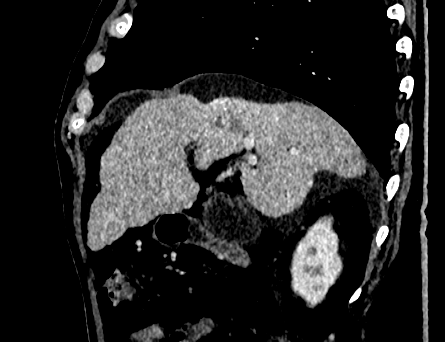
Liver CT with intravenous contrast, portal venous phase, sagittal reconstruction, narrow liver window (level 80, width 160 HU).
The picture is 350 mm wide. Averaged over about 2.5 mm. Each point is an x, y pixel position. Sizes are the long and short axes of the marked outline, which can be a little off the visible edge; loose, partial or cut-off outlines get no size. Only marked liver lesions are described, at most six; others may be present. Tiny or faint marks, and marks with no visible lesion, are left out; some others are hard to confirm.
There is an oval hypoattenuating lesion in the right lobe, measuring about 21 x 15 mm. It measures about 85 HU against about 105 HU in the liver around it.